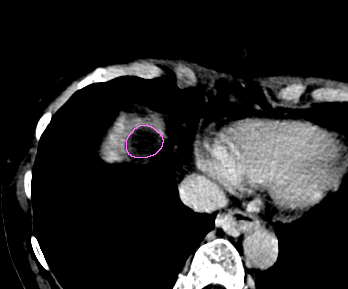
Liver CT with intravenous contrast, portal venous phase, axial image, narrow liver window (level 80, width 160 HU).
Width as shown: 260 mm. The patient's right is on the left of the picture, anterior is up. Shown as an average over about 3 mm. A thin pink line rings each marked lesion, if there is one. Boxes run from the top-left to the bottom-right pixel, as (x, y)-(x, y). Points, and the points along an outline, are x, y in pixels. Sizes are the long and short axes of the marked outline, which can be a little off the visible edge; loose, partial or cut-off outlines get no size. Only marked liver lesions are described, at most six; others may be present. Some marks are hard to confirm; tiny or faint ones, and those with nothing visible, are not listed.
There is a round hypoattenuating lesion in the liver, abutting the liver capsule, measuring about 2.7 x 2.3 cm. It is hypoattenuating to the liver parenchyma by about 80 HU (0 versus 80 HU).